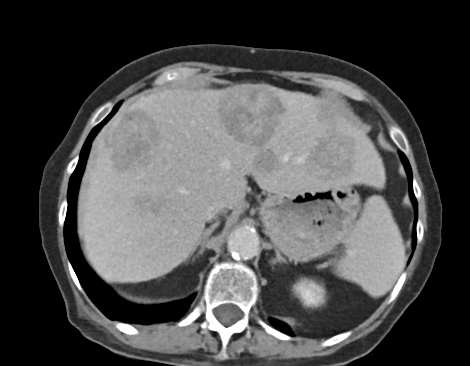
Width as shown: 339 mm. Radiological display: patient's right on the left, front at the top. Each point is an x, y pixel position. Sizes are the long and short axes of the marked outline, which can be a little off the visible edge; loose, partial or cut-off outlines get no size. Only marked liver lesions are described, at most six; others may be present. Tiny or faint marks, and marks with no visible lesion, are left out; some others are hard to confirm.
CT abdomen, transverse slice, soft-tissue window.
{"findings": "Four focal liver lesions are marked on this slice. (1) Lobulated hypoattenuating mass in the left lobe, 66 x 46 mm overall, at (250, 114). (2) Hypoattenuating lesion, 46 x 39 mm, in the liver, at (132, 142). (3) Lobulated hypoattenuating lesion in the left liver lobe, 57 x 34 mm overall, at (332, 159). (4) Ovoid hypoattenuating lesion, in the liver, at (145, 204). It is larger on the slices above.", "appearance": "Lesion 1 measures about 70 HU against about 100 HU in the liver around it. It could be a cluster of lesions or two adjacent lesions that have merged.", "impression": "Multiple liver lesions, up to 6.6 cm here. All are hypoattenuating to the liver."}